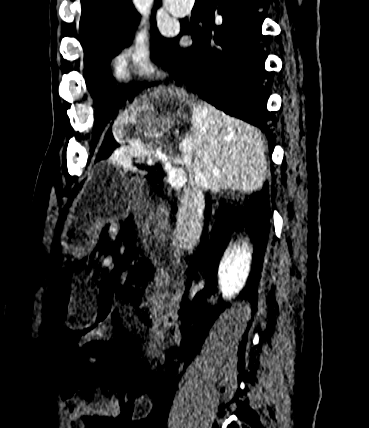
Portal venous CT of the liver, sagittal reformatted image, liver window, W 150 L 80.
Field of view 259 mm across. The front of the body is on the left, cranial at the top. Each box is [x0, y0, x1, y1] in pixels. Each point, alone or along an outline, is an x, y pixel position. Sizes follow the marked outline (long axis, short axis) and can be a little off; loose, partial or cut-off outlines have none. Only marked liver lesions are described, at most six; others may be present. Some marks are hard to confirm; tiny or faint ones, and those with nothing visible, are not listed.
A hypoattenuating lesion is seen in the liver, abutting the liver capsule. It measures about 60 HU against about 110 HU in the liver around it. It enhances only in part, measuring from about 30 to 105 HU. It lies at (160, 118).